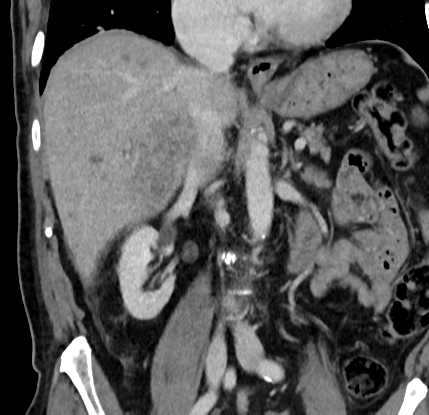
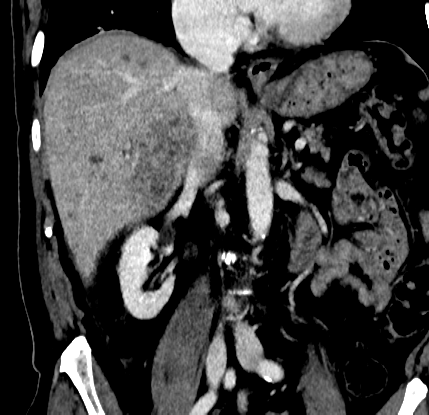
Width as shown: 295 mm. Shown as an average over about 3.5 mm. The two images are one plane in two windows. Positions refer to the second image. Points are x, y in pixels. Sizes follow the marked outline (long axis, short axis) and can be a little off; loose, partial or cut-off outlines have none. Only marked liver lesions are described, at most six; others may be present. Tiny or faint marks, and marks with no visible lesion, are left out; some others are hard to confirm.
CT abdomen with intravenous contrast, portal venous phase, coronal reconstruction, soft-tissue window, then liver window.
FINDINGS: Four focal liver lesions are marked on this plane. (1) 74 by 36 mm hypoattenuating mass mainly in the right lobe, at (159, 155). (2) Hypoattenuating lesion, 9 by 6 mm, in the right hepatic lobe, at (93, 159). (3) Hypoattenuating lesion, 5 mm, in the right lobe, at (126, 58). (4) 3 mm hypoattenuating focal lesion in the right lobe, at (143, 64). Lesions 2, 3 and 4 are too small to characterize. Lesion 1's attenuation is about 65 HU; the adjacent liver is about 95 HU.
Summary: Four liver lesions in the right lobe, the largest 7.4 cm on this plane. All are hypoattenuating to the liver.